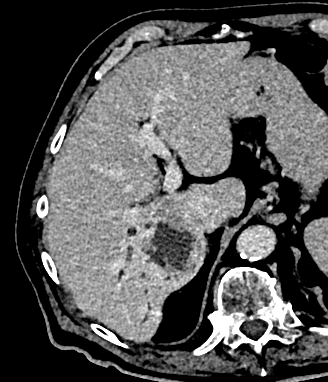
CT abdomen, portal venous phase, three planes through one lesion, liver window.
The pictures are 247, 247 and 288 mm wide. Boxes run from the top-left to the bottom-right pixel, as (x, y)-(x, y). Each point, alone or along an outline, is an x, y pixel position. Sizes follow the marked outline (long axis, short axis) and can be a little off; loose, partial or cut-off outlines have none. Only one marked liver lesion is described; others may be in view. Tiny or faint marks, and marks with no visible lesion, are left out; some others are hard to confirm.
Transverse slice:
A hypoattenuating mass is seen mainly in the right lobe. It is hypoattenuating to the liver parenchyma by about 70 HU (40 versus 110 HU). It is partially enhancing, ranging from about 15 to 105 HU. It may consist of adjoining lesions. Position: (173, 245).
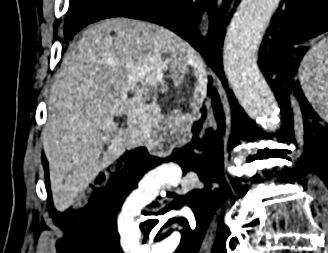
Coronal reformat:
It lies at (174, 96).
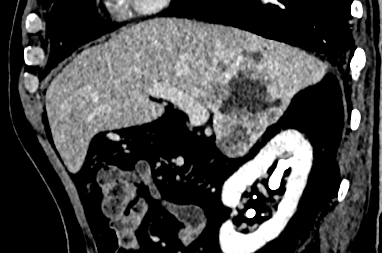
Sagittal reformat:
8.0 x 5.8 cm overall. Its edge follows (244, 50) (262, 54) (260, 65) (270, 80) (268, 92) (280, 98) (282, 104) (275, 117) (261, 119) (261, 129) (248, 148) (230, 153) (219, 144) (227, 126) (225, 115) (219, 103) (206, 100) (204, 94) (211, 82) (226, 82) (235, 75) (245, 60).
Summary: Hypoattenuating mass mainly in the right lobe.